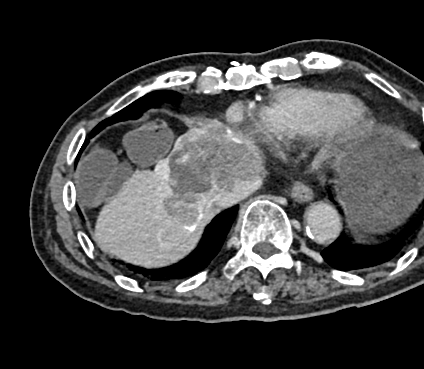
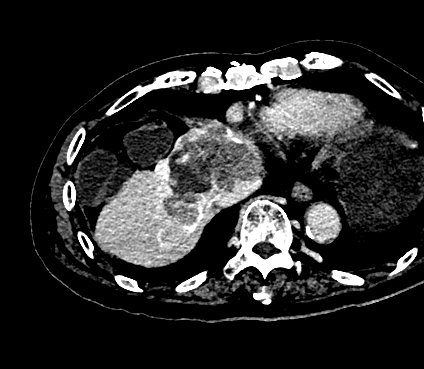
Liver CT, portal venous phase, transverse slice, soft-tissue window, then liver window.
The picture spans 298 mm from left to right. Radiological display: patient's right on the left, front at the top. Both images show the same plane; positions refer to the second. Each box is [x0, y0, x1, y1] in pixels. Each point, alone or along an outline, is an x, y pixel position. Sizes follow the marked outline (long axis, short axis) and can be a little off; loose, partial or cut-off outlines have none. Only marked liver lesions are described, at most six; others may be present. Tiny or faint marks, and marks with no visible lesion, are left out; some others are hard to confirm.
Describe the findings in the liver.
This slice shows a large hypoattenuating lesion mainly in the right lobe.
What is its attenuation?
It measures about 65 HU against about 110 HU in the liver around it. It enhances only in part, measuring from about 25 to 135 HU. Its outline is notched, as when neighboring lesions touch.
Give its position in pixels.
Location on the image: (210, 157).